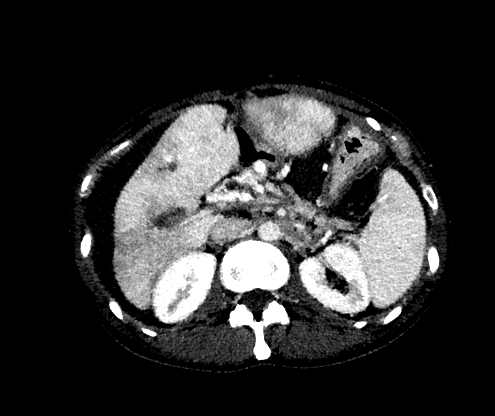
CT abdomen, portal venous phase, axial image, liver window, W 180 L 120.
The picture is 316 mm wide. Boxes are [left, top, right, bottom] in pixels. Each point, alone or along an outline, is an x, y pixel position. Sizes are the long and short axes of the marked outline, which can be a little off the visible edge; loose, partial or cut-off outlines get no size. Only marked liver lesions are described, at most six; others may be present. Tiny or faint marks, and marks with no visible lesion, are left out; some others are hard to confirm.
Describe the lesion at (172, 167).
Hypoattenuating lesion in the liver, about 4 mm. At this size it is too small to characterize.
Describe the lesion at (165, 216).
Hypoattenuating focal lesion in the right lobe. It is hypoattenuating to the liver parenchyma by about 65 HU (95 versus 160 HU). It enhances unevenly, from about 60 to 145 HU.